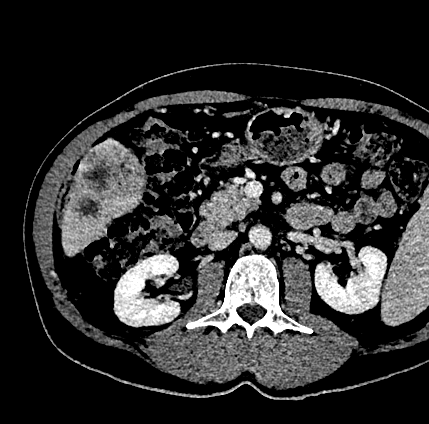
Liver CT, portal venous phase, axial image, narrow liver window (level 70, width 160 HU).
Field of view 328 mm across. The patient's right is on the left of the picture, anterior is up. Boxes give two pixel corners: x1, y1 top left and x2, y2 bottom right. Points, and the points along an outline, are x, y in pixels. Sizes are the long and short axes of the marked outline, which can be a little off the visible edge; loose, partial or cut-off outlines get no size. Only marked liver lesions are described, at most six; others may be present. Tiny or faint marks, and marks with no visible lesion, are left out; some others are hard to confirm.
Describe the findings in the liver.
There is a large lobulated hypoattenuating lesion in the right lobe. This slice passes near its lower end.
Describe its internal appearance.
Its attenuation is about 60 HU; the adjacent liver is about 85 HU. It enhances only in part, measuring from about 20 to 85 HU. Its outline is notched, as when neighboring lesions touch.
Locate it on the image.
Location on the image: (109, 173).